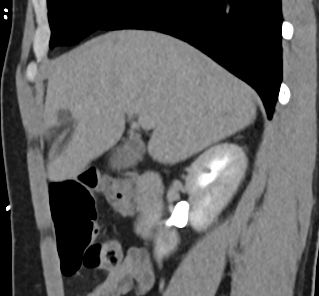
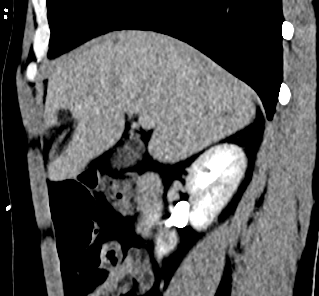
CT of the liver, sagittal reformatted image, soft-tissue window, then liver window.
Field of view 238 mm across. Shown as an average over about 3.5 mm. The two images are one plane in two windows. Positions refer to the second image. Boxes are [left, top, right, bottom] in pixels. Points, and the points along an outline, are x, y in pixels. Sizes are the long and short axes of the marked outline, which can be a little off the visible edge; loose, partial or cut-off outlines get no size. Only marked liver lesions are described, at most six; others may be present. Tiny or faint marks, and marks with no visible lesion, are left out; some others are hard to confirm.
This plane shows two marked liver lesions. (1) Rounded hypoattenuating focal lesion, 13 x 12 mm, in the liver, within [57, 109, 71, 124]. (2) Hypoattenuating lesion, 4 mm, in the liver, within [113, 39, 117, 42]. Lesion 2 is too small to characterize. Lesion 1 is hypoattenuating to the liver parenchyma by about 65 HU (10 versus 75 HU). It is well defined.